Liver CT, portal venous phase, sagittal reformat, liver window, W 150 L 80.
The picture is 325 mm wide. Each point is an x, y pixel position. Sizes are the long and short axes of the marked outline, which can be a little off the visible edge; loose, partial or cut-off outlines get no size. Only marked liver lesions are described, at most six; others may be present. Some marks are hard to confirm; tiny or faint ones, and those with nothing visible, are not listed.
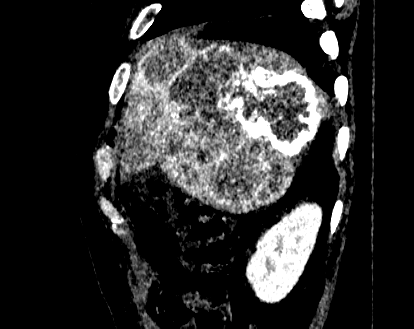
- Findings: A large heterogeneous mass lesion is seen in the right hepatic lobe, subcapsular.
- Appearance: It could be a cluster of lesions or two adjacent lesions that have merged. A markedly hyperattenuating focus of over 300 HU lies within it.
- Position: It lies at (243, 130).
- Impression: Large heterogeneous mass lesion in the right hepatic lobe on this plane.